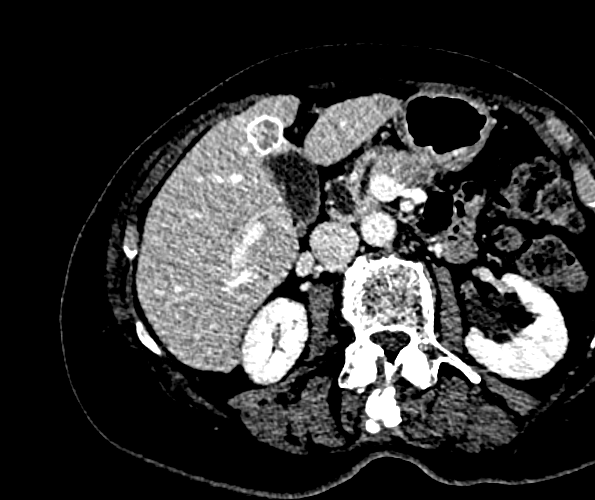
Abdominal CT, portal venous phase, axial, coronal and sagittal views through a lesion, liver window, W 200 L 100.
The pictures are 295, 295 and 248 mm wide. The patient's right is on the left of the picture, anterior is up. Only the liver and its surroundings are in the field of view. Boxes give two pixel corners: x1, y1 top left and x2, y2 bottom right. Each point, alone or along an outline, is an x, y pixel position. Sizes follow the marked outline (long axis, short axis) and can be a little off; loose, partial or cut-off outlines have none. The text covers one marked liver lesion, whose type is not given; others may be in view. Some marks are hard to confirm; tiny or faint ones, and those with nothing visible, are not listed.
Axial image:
A nearly isoattenuating lesion is seen in the liver. Its attenuation is about 125 HU; the adjacent liver is about 130 HU. Position: (265, 134).
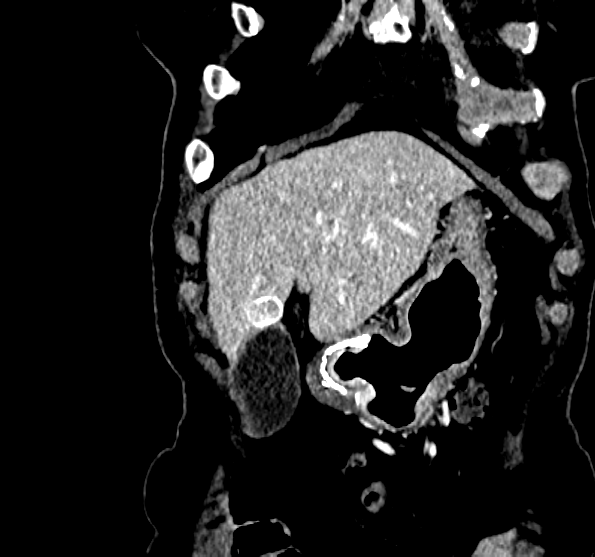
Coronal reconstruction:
15 x 14 mm. Position: x1=251 y1=298 x2=278 y2=326.
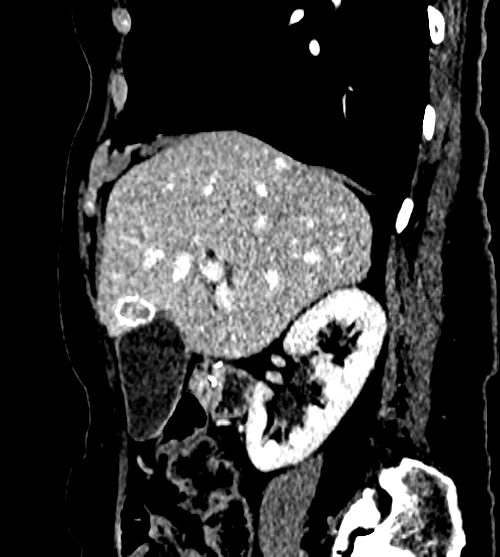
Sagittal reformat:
It lies at (132, 312).
Conclusion: Nearly isoattenuating lesion in the liver.